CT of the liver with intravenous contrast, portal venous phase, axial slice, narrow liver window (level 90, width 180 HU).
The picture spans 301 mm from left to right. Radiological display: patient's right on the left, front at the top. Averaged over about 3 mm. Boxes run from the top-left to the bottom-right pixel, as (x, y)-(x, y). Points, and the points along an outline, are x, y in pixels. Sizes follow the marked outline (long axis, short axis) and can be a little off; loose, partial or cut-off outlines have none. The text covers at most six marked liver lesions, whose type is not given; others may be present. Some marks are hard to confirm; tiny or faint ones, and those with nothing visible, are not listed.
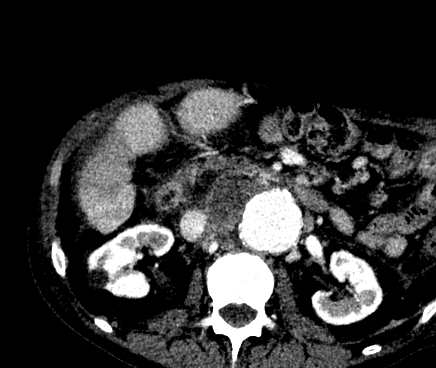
Findings: Faintly hypoattenuating lesion in the right liver lobe. It is hypoattenuating to the liver parenchyma by about 15 HU (95 versus 110 HU). It lies at (104, 171).
Summary: Faintly hypoattenuating lesion in the right liver lobe on this slice.